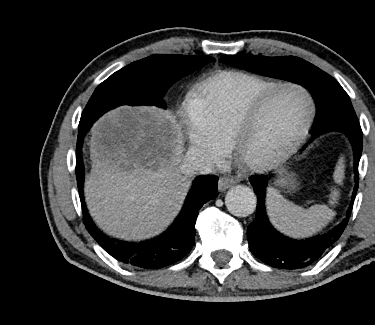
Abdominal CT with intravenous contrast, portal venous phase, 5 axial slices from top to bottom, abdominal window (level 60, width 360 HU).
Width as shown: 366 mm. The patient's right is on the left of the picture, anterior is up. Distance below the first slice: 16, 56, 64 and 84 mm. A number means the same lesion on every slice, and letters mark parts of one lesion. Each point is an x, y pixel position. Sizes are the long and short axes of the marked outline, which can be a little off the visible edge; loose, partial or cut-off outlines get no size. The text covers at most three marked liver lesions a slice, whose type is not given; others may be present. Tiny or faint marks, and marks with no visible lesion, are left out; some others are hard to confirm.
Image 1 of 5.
(1) There is an oval poorly enhancing, hypoattenuating mass mostly in the right hepatic lobe, subcapsular, measuring about 88 by 64 mm. It is hypoattenuating to the liver parenchyma by about 40 HU (40 versus 80 HU).
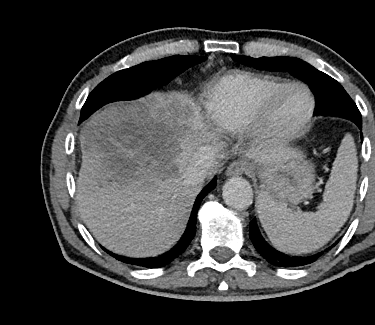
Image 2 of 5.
(1) Hypoattenuating, poorly enhancing lesion mainly in the right lobe, about 121 by 87 mm. It measures about 45 HU against about 80 HU in the liver around it.
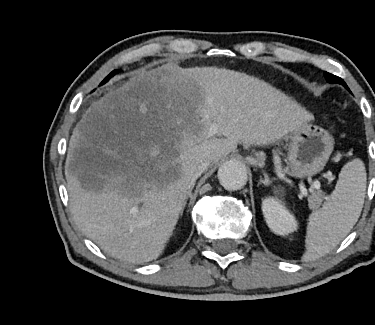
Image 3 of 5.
(1) This slice shows a poorly enhancing, hypoattenuating mass mainly in the right lobe, about 156 by 108 mm. It measures about 40 HU against about 90 HU in the liver around it.
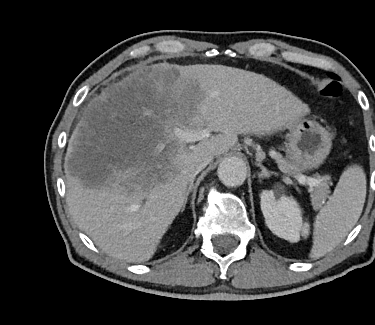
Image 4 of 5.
(1) This slice shows a hypoattenuating, poorly enhancing lesion mainly in the right lobe, about 155 by 107 mm. It measures about 35 HU against about 90 HU in the liver around it.
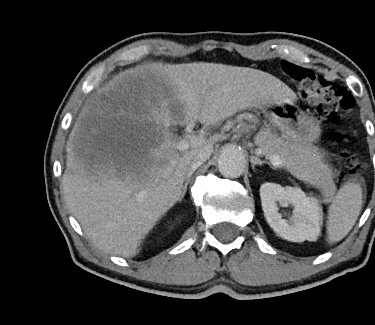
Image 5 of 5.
(1) Poorly enhancing, hypoattenuating mass lesion mainly in the right lobe, about 126 by 99 mm. It measures about 40 HU against about 85 HU in the liver around it.
IMPRESSION: One liver lesion is marked in the scan in the right lobe. It spans 138 mm transverse, 133 mm anteroposterior and 166 mm craniocaudal, volume about 1,100 mL.